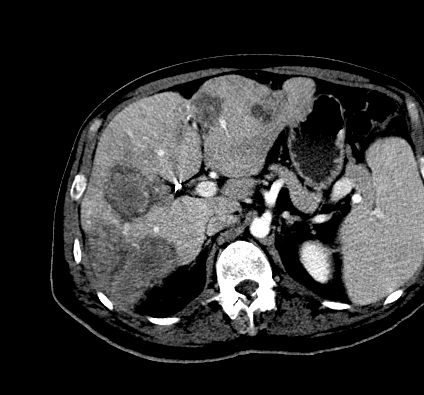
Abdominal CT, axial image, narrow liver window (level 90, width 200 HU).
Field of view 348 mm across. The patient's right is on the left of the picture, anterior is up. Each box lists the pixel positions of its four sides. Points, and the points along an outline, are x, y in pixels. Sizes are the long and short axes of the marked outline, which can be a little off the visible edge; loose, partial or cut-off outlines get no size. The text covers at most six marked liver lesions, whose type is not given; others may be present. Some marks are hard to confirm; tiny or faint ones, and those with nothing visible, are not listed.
There are four marked areas on this slice; they are parts of two liver lesions. (1a) Hypoattenuating part, 76 by 46 mm, in the right liver lobe, outline (101, 227) (109, 227) (113, 229) (133, 244) (147, 236) (165, 239) (170, 242) (175, 248) (177, 256) (176, 266) (163, 276) (146, 283) (139, 290) (135, 292) (123, 293) (112, 289) (102, 283) (96, 277) (90, 269) (86, 259) (86, 250) (90, 235) (93, 231). (1b) Hypoattenuating part, 50 by 41 mm, in the right liver lobe, outline (119, 162) (126, 162) (138, 168) (150, 182) (154, 195) (154, 202) (149, 210) (142, 216) (136, 217) (130, 221) (122, 220) (115, 213) (104, 197) (104, 183) (108, 176) (109, 169) (113, 164). (2) Oval hypoattenuating mass, 34 by 25 mm, mainly in the left lobe, outline (200, 93) (207, 93) (216, 96) (221, 101) (221, 108) (217, 122) (207, 133) (203, 132) (201, 124) (195, 119) (191, 104) (194, 98). (1c) Hypoattenuating part in the left lobe, at (266, 113). Part 1a's attenuation is about 65 HU; the adjacent liver is about 100 HU.